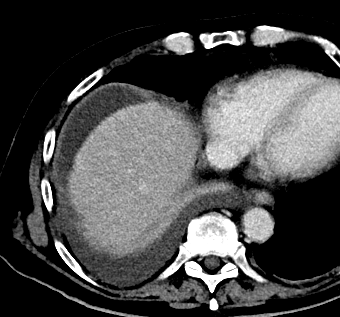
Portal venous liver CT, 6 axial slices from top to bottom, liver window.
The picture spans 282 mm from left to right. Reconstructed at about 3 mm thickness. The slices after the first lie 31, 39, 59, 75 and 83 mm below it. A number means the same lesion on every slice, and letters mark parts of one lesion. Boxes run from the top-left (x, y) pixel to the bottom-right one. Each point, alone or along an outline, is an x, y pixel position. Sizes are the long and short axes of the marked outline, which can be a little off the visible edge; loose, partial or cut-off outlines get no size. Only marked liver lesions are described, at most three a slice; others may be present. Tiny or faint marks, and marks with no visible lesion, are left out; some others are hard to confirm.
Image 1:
No focal liver lesion is marked on this slice.
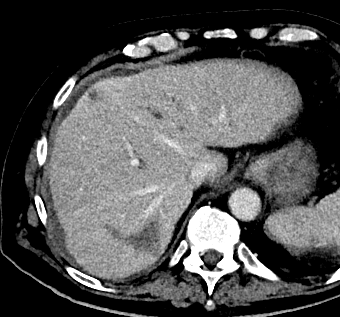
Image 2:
Two marked liver lesions are seen on this slice. (1) 32 x 28 mm round poorly enhancing, hypoattenuating lesion in the right lobe, toward the back, within (127, 218) to (160, 254). (2) Rounded hypoattenuating, poorly enhancing focal lesion, in the right lobe, anteriorly, at (94, 95). This slice passes near its upper end. Lesion 1's attenuation is about 50 HU; the adjacent liver is about 95 HU.
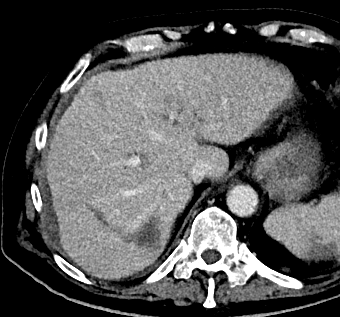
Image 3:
(1) This slice shows a hypoattenuating, poorly enhancing mass in the right lobe, toward the back, about 32 x 26 mm. Its attenuation is about 50 HU; the adjacent liver is about 90 HU. Location on the image: (128, 215) to (162, 251).
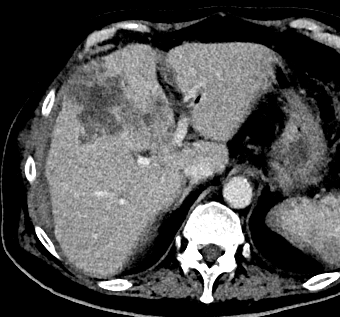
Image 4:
(2) A hypoattenuating, poorly enhancing lesion is seen mainly in the right lobe; it measures about 91 x 72 mm overall on this slice. Its attenuation is about 55 HU; the adjacent liver is about 90 HU. It may consist of adjoining lesions. Outline: 98,59 104,60 107,75 118,75 122,78 126,95 139,108 144,109 157,97 165,98 169,109 168,119 151,129 124,129 114,135 102,135 82,143 79,140 83,132 78,118 80,107 66,98 64,88 78,69.
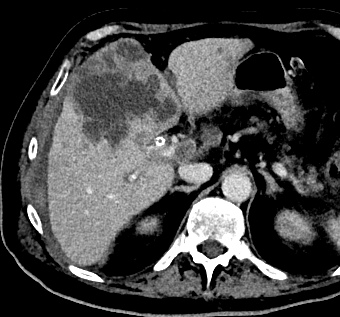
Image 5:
This slice shows at least two marked liver lesions. (2) Poorly enhancing, hypoattenuating mass lesion in the liver, 97 x 92 mm overall, within (66, 40) to (177, 148). (3) Hypoattenuating lesion, 3 mm, in the left lobe, within (218, 48) to (221, 51). At this size, lesion 3 is too small to characterize. Lesion 2 measures about 35 HU against about 90 HU in the liver around it. Its outline is notched, as when neighboring lesions touch.
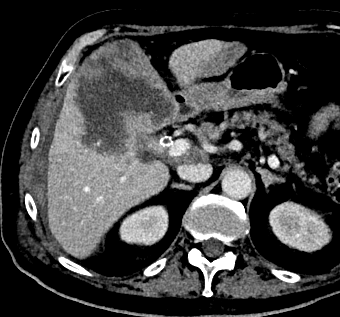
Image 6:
(2) There is a hypoattenuating, poorly enhancing lesion in the liver, measuring about 103 x 80 mm overall. Its attenuation is about 35 HU; the adjacent liver is about 90 HU. It may consist of adjoining lesions. It lies within (74, 40) to (175, 161).
Impression: These slices show three marked liver lesions in both lobes.